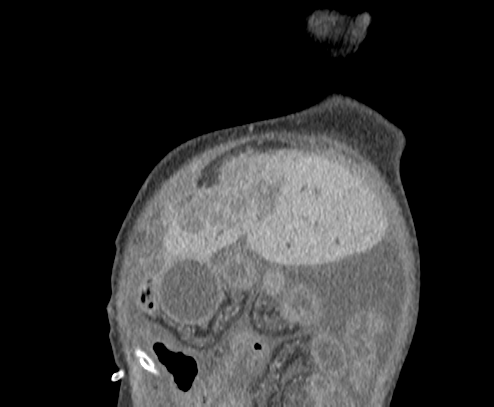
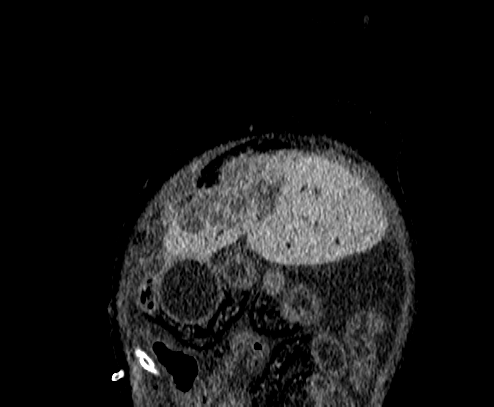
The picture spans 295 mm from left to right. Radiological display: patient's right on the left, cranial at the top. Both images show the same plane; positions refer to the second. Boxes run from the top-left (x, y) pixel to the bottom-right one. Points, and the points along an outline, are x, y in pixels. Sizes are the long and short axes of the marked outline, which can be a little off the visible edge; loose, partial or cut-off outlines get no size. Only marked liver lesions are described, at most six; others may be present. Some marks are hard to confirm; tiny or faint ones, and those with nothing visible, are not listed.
Portal venous abdominal CT, coronal reformat, soft-tissue window, then liver window.
- Findings: There is a large lobulated hypoattenuating lesion in the left hepatic lobe.
- Appearance: It measures about 70 HU against about 100 HU in the liver around it. It may consist of adjoining lesions.
- Position: It lies at (250, 189).
- Impression: Large lobulated hypoattenuating lesion in the left hepatic lobe.